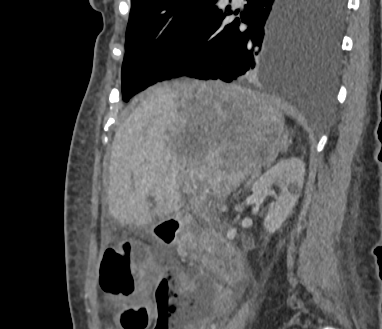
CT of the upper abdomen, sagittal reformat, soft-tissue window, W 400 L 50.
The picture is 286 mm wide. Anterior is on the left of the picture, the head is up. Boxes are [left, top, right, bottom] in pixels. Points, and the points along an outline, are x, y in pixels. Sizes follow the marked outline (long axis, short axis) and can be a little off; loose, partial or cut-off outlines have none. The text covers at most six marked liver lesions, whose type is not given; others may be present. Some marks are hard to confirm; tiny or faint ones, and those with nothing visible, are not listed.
- Findings: There is a hypoattenuating mass mostly in the right hepatic lobe, subcapsular, measuring about 94 by 77 mm.
- Appearance: It measures about 45 HU against about 75 HU in the liver around it.
- Position: Its edge follows 186,80 200,83 212,81 243,88 273,105 282,123 283,140 281,147 256,174 245,176 220,191 216,188 216,180 211,178 204,168 195,168 180,162 166,146 166,129 171,128 178,119 177,100 172,85.
- Impression: Hypoattenuating mass, 9.4 cm, mostly in the right hepatic lobe.